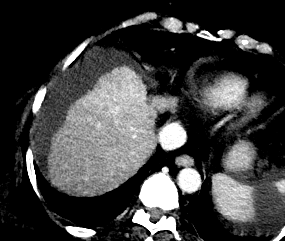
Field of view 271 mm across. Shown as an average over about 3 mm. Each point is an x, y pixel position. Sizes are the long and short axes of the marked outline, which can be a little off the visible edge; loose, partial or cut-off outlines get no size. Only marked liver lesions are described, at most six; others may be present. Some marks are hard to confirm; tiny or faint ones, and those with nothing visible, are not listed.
CT abdomen, portal venous phase, transverse slice, liver window.
This slice shows a hyperattenuating mass in the liver. Its attenuation is about 100 HU; the adjacent liver is about 80 HU. It lies at (119, 89).